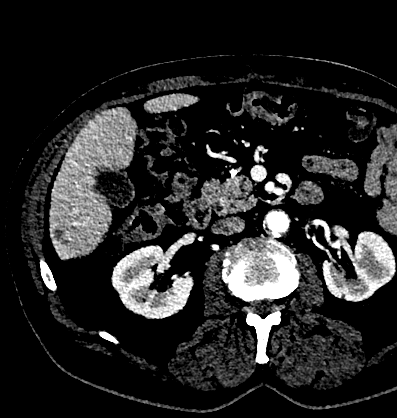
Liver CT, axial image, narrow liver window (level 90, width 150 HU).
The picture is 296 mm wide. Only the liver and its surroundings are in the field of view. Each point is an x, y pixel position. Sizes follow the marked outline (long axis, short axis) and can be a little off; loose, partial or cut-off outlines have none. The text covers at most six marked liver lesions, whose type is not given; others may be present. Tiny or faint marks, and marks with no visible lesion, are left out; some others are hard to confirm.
Findings: Hypoattenuating focal lesion in the right liver lobe. It is larger on the slices above. It lies at (58, 234).
Summary: Hypoattenuating focal lesion in the right liver lobe on this slice.